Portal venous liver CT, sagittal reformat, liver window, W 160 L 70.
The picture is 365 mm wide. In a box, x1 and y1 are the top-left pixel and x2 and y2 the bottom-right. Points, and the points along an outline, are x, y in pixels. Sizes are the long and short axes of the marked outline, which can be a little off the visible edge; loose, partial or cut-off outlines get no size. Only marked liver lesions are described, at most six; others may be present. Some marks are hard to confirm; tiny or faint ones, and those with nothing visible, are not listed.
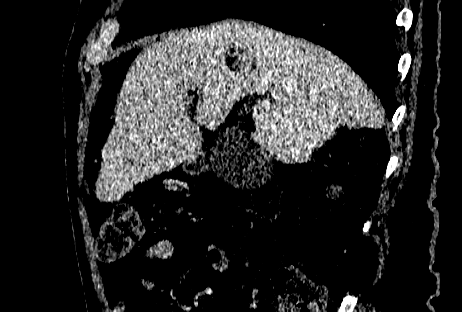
Two focal liver lesions are marked on this plane. (1) 19 by 18 mm round hypoattenuating focal lesion in the right lobe, outline 232,48 243,49 248,57 247,64 238,71 231,70 226,64 226,56. (2) Hypoattenuating focal lesion in the right liver lobe, at (252, 66). Lesion 1 measures about 40 HU against about 85 HU in the liver around it.